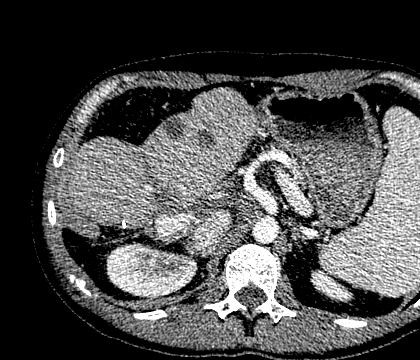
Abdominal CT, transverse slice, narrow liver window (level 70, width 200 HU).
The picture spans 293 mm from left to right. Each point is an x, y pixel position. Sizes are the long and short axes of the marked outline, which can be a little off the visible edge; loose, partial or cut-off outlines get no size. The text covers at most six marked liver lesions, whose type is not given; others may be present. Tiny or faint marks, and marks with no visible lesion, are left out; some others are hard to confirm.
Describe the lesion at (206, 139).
Round hypoattenuating lesion in the liver, about 1.3 x 1.1 cm. It measures about 40 HU against about 90 HU in the liver around it.
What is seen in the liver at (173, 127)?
Hypoattenuating lesion in the liver, abutting the liver capsule, about 1.6 x 1.3 cm. It is hypoattenuating to the liver parenchyma by about 50 HU (35 versus 85 HU).